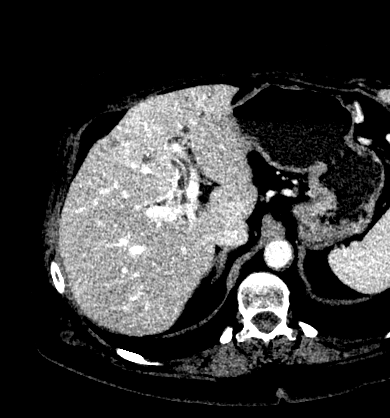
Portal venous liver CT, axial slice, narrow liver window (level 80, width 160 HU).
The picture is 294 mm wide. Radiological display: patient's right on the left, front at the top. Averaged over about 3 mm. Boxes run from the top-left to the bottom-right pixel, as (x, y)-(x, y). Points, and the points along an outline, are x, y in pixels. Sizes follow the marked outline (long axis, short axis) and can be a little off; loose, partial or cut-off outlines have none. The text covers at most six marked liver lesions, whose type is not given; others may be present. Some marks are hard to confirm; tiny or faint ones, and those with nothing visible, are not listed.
Description: There is a hypoattenuating lesion in the right lobe, anteriorly, measuring about 0.6 cm. It is too small to characterize. Its edge follows (111, 140) (115, 140) (116, 144) (112, 146) (110, 144).
Impression: Hypoattenuating lesion in the right lobe, up to 6 mm here.